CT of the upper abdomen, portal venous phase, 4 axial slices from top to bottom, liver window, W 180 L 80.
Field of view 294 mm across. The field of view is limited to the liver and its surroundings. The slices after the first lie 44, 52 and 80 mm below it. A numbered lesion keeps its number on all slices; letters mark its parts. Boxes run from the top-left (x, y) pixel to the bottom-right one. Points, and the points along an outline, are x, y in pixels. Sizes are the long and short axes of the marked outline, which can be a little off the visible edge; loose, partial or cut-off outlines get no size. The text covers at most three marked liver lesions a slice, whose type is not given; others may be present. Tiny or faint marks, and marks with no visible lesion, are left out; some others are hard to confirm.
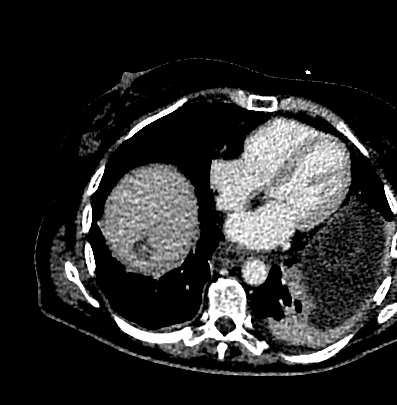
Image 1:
(1) A round poorly enhancing, hypoattenuating lesion is seen in the right liver lobe; it measures about 16 x 14 mm on this slice. It is hypoattenuating to the liver parenchyma by about 35 HU (50 versus 85 HU). Its bounding box is (133, 238) to (153, 258).
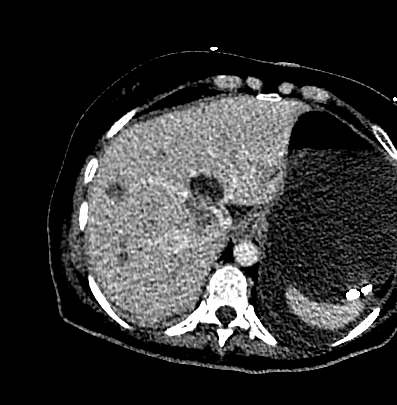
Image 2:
This slice shows four marked liver lesions. (2) 40 x 26 mm hypoattenuating mass lesion in the liver, within (185, 175) to (223, 228). (3) 15 x 12 mm poorly enhancing, hypoattenuating lesion in the right lobe, within (106, 183) to (125, 199). (4) Hypoattenuating, poorly enhancing lesion in the right hepatic lobe, at (122, 255). Lesion 2 measures about 45 HU against about 95 HU in the liver around it. It enhances only in part, measuring from about 0 to 85 HU.
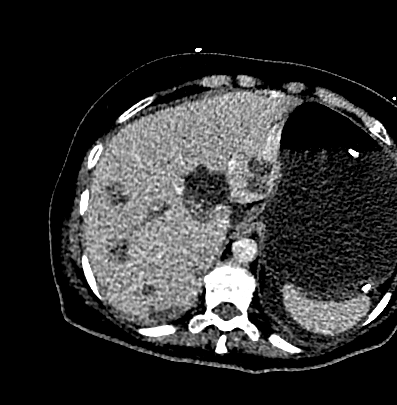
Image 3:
Six focal liver lesions are marked on this slice. (2) Hypoattenuating lesion, 42 x 34 mm, in the liver, within (183, 166) to (228, 222). (5) Oval hypoattenuating focal lesion, 29 x 21 mm, mainly in the left lobe, within (245, 157) to (272, 194). (3) Hypoattenuating, poorly enhancing focal lesion, 19 x 16 mm, in the right liver lobe, within (106, 182) to (129, 205). Lesion 2 is hypoattenuating to the liver parenchyma by about 70 HU (25 versus 95 HU). It is partially enhancing, ranging from about 0 to 75 HU.
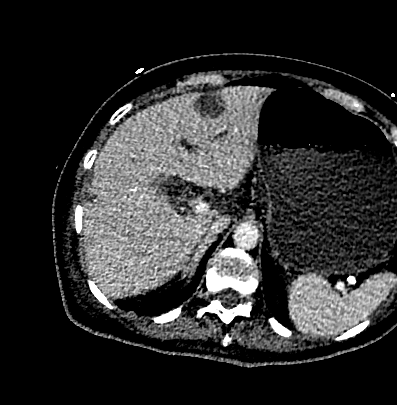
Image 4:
This slice shows at least two marked liver lesions. (6) 24 x 22 mm round hypoattenuating lesion in the left hepatic lobe, within (195, 87) to (224, 117). (7) 8 x 5 mm hypoattenuating lesion in the right lobe, within (87, 195) to (96, 201). At this size, lesion 7 is too small to characterize. Lesion 6's attenuation is about 35 HU; the adjacent liver is about 95 HU. Its margin is well defined.
Impression: These slices show nine marked liver lesions in both lobes. The largest has a longest axial diameter of 43 mm over all slices, spans 34 mm from top to bottom and holds about 21 mL.